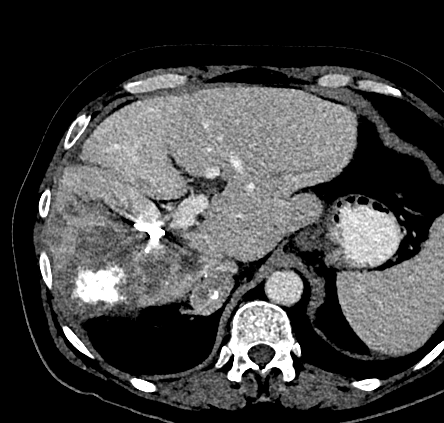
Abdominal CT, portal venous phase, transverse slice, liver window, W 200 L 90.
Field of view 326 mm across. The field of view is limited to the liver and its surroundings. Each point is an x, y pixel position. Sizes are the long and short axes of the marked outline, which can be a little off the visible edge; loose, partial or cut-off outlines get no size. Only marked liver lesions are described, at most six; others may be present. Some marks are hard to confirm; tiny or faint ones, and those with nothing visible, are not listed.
{"findings": "A large lesion is seen mostly in the right hepatic lobe, subcapsular.", "position": "(122, 275).", "impression": "Large lesion mostly in the right hepatic lobe."}